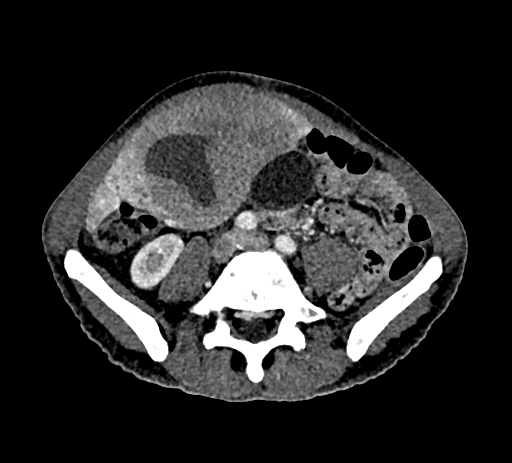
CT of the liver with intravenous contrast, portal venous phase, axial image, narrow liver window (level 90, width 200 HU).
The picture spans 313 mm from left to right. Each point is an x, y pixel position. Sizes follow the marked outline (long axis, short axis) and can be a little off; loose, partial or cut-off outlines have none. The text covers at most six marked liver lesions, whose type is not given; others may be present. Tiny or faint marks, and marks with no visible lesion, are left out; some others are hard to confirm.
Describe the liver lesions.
An ovoid hypoattenuating lesion is seen in the liver; it measures about 97 by 74 mm on this slice.
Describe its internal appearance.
It measures about 70 HU against about 105 HU in the liver around it. It enhances only in part, measuring from about 30 to 95 HU.